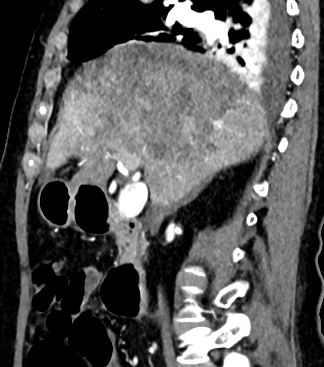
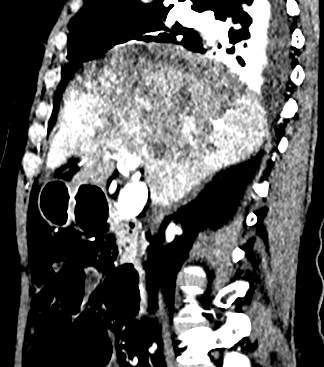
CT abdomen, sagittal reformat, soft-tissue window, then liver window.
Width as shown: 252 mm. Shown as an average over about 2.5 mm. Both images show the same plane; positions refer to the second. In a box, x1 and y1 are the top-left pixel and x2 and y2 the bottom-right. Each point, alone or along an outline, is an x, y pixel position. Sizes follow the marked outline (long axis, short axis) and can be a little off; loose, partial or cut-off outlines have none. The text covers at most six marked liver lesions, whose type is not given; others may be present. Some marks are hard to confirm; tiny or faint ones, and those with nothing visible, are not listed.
FINDINGS: Large heterogeneous lesion in the liver. Its attenuation is heterogeneous, from about 35 to 110 HU. Position: (186, 103).
Impression: Large heterogeneous lesion in the liver on this plane.